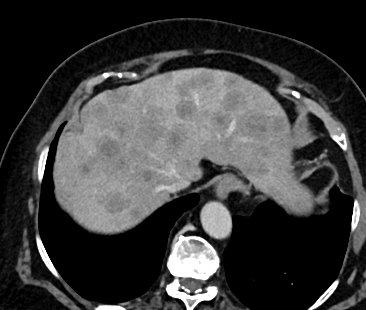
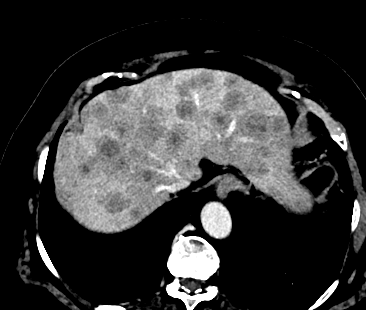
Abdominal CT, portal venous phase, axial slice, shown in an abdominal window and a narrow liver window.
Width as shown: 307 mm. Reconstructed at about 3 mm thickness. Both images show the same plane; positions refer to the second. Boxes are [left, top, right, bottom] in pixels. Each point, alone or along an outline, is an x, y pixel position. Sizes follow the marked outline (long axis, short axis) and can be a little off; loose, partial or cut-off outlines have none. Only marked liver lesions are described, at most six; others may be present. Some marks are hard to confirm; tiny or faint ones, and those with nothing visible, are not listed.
There are at least eight marked areas on this slice; they are parts of at least four liver lesions. (1a) Large slightly hypoattenuating part, in the left hepatic lobe, at (245, 110). (1b) Large lobulated slightly hypoattenuating part, in the liver, subcapsular, at (119, 107). (2) Hypoattenuating mass lesion, 3.3 x 2.1 cm, in the liver, outline 104,136 113,138 122,145 123,149 122,156 126,161 126,166 124,168 118,169 115,167 113,161 105,160 98,156 96,144 97,141. (1c) Hypoattenuating part in the right hepatic lobe, at (116, 202). (1d) Hypoattenuating part in the liver, at (147, 176). (1e) Hypoattenuating part, 1.1 x 0.9 cm, in the right lobe, toward the back, outline 132,208 139,209 141,211 141,216 138,218 134,218 130,213 130,210. Part 1a measures about 80 HU against about 95 HU in the liver around it. It could be a cluster of lesions or two adjacent lesions that have merged.